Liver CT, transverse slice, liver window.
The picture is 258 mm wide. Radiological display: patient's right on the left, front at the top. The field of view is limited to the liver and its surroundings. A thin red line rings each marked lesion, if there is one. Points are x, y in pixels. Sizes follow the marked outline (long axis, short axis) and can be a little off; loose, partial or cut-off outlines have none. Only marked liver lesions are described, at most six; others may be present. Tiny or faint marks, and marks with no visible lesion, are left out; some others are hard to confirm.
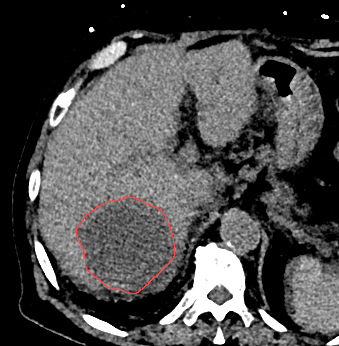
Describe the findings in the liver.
Lesion in the right liver lobe, about 7.6 x 7.0 cm.